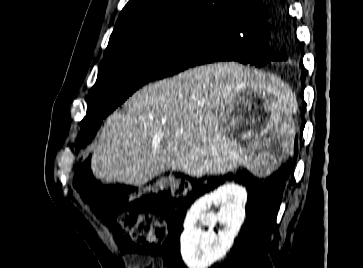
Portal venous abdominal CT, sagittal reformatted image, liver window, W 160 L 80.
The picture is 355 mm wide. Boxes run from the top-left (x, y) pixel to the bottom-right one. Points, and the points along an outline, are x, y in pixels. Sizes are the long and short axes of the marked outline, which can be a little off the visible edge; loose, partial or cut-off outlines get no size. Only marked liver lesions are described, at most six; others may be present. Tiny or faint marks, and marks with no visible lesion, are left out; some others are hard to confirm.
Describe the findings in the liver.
Large hypoattenuating lesion in the right lobe.
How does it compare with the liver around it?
Its attenuation is about 75 HU; the adjacent liver is about 100 HU. It enhances unevenly, from about 40 to 105 HU.
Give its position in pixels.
It lies at (251, 123).